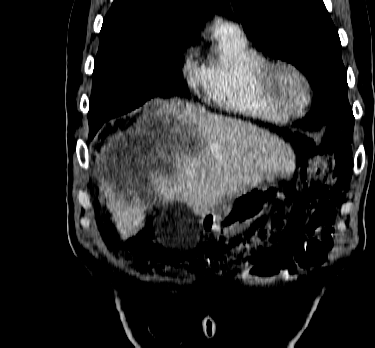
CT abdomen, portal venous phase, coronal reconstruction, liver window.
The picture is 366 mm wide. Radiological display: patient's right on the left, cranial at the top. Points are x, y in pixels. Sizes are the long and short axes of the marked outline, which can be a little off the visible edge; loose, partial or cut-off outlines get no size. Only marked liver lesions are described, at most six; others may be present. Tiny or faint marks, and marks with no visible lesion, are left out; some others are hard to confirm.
Findings: A large lobulated poorly enhancing, hypoattenuating mass lesion is seen in the liver. It measures about 45 HU against about 90 HU in the liver around it. It could be a cluster of lesions or two adjacent lesions that have merged. Position: (137, 157).
Summary: Large lobulated poorly enhancing, hypoattenuating mass lesion in the liver.